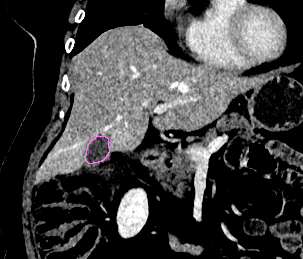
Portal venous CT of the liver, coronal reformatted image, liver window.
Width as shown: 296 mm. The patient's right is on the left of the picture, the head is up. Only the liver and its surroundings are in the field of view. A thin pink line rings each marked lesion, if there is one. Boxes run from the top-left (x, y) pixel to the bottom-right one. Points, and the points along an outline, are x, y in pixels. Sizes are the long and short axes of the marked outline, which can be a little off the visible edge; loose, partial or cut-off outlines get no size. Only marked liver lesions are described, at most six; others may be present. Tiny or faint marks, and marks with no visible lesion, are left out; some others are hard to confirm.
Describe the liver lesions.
Ovoid poorly enhancing, hypoattenuating lesion in the right lobe, about 29 x 20 mm.
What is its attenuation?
Its attenuation is about 45 HU; the adjacent liver is about 95 HU.